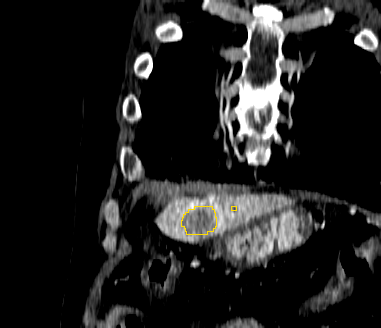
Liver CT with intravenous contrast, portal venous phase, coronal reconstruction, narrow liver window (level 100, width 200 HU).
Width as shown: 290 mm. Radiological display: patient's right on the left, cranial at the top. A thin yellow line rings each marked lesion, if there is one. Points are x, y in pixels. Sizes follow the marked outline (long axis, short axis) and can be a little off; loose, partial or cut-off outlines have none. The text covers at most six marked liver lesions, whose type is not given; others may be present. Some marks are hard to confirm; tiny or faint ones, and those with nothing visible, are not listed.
Findings: Two focal liver lesions are marked on this plane. (1) Hypoattenuating focal lesion, 27 by 23 mm, mainly in the left lobe, at (202, 219). (2) Hypoattenuating focal lesion, 3 mm, in the left lobe, at (233, 208). At this size, lesion 2 is too small to characterize. Lesion 1 is hypoattenuating to the liver parenchyma by about 40 HU (95 versus 135 HU).
Conclusion: Two liver lesions in the left lobe, the largest 2.7 cm on this plane.